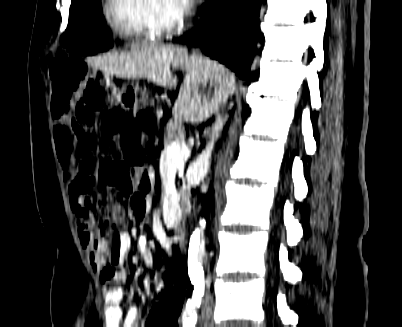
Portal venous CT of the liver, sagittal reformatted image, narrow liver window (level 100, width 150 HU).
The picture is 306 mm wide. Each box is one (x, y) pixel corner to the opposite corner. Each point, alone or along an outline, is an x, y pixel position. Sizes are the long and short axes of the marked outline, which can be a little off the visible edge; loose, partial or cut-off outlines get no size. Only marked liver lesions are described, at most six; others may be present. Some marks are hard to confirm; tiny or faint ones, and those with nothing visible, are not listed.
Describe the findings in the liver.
Hypoattenuating lesion in the liver.
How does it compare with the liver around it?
It measures about 80 HU against about 125 HU in the liver around it.
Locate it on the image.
Position: (205, 88).